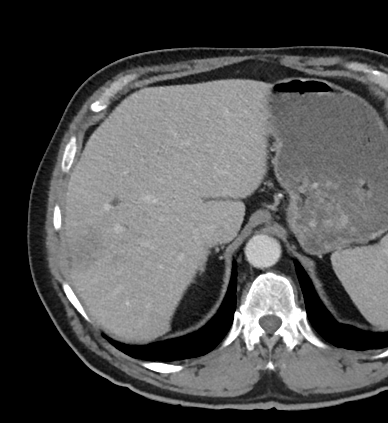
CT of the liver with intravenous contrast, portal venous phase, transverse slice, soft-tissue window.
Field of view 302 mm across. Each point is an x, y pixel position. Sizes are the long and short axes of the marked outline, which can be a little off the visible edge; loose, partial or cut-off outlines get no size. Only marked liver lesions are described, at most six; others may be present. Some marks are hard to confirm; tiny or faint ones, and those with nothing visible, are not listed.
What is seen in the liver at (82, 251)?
Hypoattenuating lesion in the right liver lobe, about 39 by 29 mm. Its attenuation is about 65 HU; the adjacent liver is about 90 HU.
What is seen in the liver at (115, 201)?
Hypoattenuating lesion in the right liver lobe, about 7 mm. It is too small to characterize.